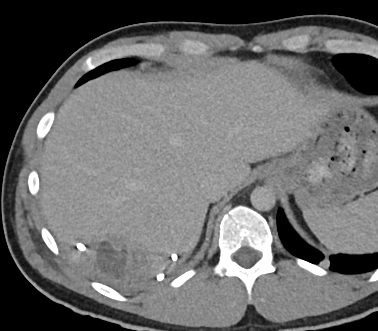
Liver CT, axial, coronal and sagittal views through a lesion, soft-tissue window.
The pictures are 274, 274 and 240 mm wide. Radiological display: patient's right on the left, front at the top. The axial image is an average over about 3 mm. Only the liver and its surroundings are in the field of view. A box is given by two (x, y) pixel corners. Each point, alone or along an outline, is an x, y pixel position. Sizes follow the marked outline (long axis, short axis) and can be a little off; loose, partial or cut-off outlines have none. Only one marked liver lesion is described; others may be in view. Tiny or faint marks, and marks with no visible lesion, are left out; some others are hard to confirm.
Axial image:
There is an ovoid hypoattenuating mass in the right lobe, toward the back, measuring about 47 x 34 mm. It is hypoattenuating to the liver parenchyma by about 35 HU (45 versus 80 HU). Its attenuation is heterogeneous, from about 10 to 70 HU. It lies within (92, 233)-(149, 287).
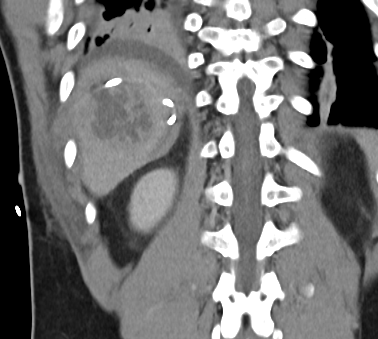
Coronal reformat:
52 x 45 mm. Position: (91, 84)-(152, 147).
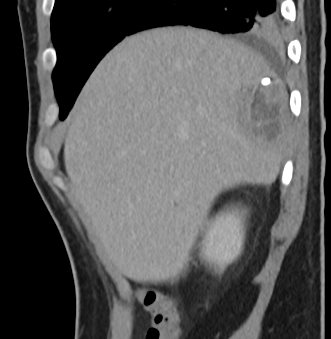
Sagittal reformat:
48 x 38 mm. Location on the image: (233, 84)-(283, 147).
Conclusion: Ovoid hypoattenuating mass in the right lobe.